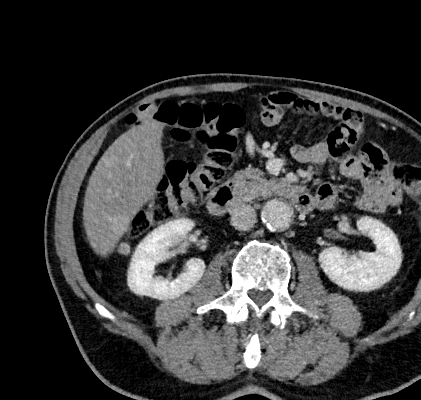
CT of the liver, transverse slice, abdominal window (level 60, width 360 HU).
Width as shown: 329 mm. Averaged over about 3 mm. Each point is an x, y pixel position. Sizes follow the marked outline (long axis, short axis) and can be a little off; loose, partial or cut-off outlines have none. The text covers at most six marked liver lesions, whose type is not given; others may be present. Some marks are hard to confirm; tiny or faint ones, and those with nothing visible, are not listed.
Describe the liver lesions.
A rounded hyperattenuating lesion is seen in the right lobe, abutting the liver capsule; it measures about 12 by 11 mm on this slice.
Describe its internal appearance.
It is hyperattenuating to the liver parenchyma by about 25 HU (95 versus 70 HU).
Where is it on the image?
It lies at (120, 224).